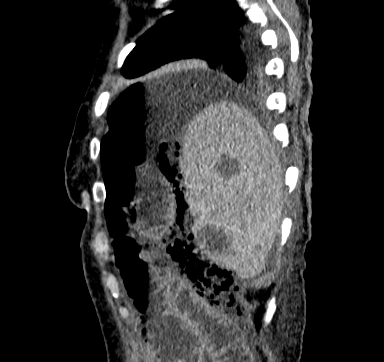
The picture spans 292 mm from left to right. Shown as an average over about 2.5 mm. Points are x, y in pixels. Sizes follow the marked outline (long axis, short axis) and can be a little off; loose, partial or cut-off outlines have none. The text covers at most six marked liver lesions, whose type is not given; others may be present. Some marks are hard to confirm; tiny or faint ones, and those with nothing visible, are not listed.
Liver CT, sagittal reformat, liver window.
- Findings: This plane shows at least two marked liver lesions. (1) Hypoattenuating lesion, 27 x 22 mm, in the right hepatic lobe, at (217, 241). (2) 19 x 18 mm rounded hypoattenuating lesion in the right lobe, at (227, 166).
- Appearance: Lesion 1 measures about 25 HU against about 65 HU in the liver around it.
- Impression: Multiple liver lesions in the right lobe, up to 2.7 cm here.